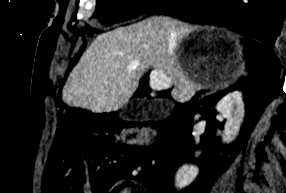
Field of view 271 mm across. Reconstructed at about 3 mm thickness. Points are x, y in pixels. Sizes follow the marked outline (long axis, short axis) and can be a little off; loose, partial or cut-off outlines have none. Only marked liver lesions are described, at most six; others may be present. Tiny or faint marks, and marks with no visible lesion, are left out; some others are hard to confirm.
CT abdomen with intravenous contrast, portal venous phase, sagittal reformatted image, narrow liver window (level 80, width 160 HU).
Findings: There is a rounded hypoattenuating mass lesion in the right liver lobe, measuring about 65 by 60 mm. Its attenuation is about 25 HU; the adjacent liver is about 90 HU.
Summary: Rounded hypoattenuating mass lesion in the right liver lobe, up to 6.5 cm here.